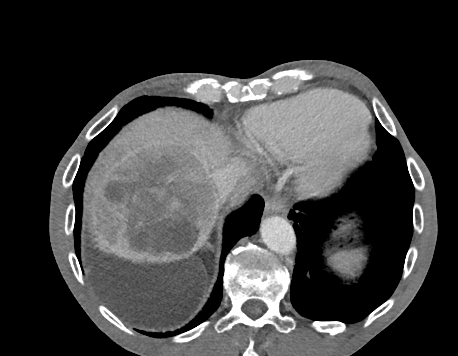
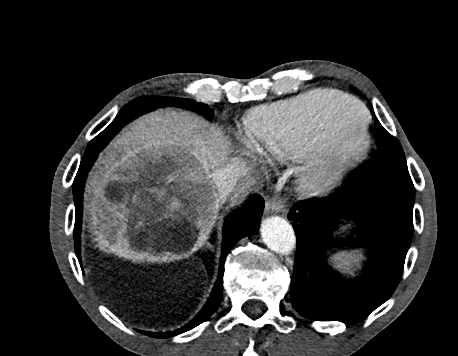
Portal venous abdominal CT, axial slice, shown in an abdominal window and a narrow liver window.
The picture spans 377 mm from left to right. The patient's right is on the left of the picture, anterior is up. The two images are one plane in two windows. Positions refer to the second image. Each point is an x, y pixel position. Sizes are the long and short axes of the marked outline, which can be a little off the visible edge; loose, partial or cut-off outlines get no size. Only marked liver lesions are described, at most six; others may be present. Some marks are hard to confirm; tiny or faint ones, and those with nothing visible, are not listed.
- Findings: This slice shows a rounded hypoattenuating mass lesion mostly in the right hepatic lobe, about 104 x 90 mm.
- Appearance: Its attenuation is about 55 HU; the adjacent liver is about 90 HU. It is partially enhancing, ranging from about 20 to 85 HU.
- Impression: Rounded hypoattenuating mass lesion, 10.4 cm, mostly in the right hepatic lobe.